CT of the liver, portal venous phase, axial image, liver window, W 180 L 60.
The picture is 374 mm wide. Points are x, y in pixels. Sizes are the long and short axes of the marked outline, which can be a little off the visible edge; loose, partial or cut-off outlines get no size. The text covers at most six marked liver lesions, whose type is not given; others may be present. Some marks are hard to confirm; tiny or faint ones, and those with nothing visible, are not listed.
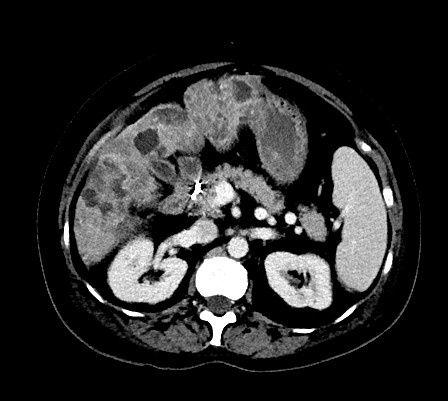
Description: There are at least six marked areas on this slice; they are parts of at least two liver lesions. (1) Lobulated hypoattenuating lesion in the right liver lobe, subcapsular, at (107, 193). (2a) Hypoattenuating part, 29 x 24 mm, in the liver, at (147, 142). (2b) Oval poorly enhancing, hypoattenuating part, 31 x 18 mm, mainly in the left lobe, subcapsular, at (170, 114). (2c) Mildly hypoattenuating part in the left hepatic lobe, at (217, 130). (2d) 20 x 16 mm hypoattenuating part in the left liver lobe, at (241, 92). (2e) Slightly hypoattenuating part, in the left liver lobe, at (193, 143). Lesion 1 measures about 45 HU against about 65 HU in the liver around it. It enhances only in part, measuring from about 15 to 70 HU. Its outline is notched, as when neighboring lesions touch.
Conclusion: Multiple liver lesions in both lobes. All are hypoattenuating to the liver.